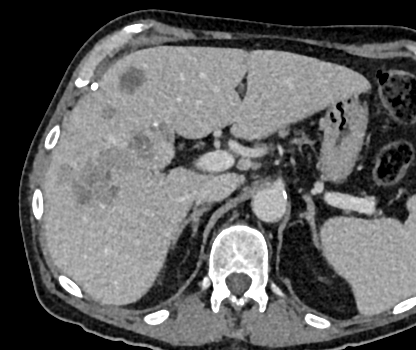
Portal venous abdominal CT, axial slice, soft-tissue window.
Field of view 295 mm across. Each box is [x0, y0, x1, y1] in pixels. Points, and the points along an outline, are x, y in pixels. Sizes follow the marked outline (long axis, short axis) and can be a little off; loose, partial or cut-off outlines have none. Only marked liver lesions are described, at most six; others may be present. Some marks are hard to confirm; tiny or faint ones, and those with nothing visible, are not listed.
Description: This slice shows three marked liver lesions. (1) Large hypoattenuating mass mainly in the right lobe, at (94, 180). (2) Poorly enhancing, hypoattenuating focal lesion, 2.0 x 1.6 cm, in the liver, within [119, 67, 145, 93]. (3) Hypoattenuating focal lesion in the right hepatic lobe, toward the front, at (108, 112). This slice passes near its lower end. Lesion 1 is hypoattenuating to the liver parenchyma by about 25 HU (80 versus 105 HU). It shows heterogeneous contrast enhancement, from about 45 to 105 HU. It may consist of adjoining lesions.
Impression: Three liver lesions on this slice. All are hypoattenuating to the liver.